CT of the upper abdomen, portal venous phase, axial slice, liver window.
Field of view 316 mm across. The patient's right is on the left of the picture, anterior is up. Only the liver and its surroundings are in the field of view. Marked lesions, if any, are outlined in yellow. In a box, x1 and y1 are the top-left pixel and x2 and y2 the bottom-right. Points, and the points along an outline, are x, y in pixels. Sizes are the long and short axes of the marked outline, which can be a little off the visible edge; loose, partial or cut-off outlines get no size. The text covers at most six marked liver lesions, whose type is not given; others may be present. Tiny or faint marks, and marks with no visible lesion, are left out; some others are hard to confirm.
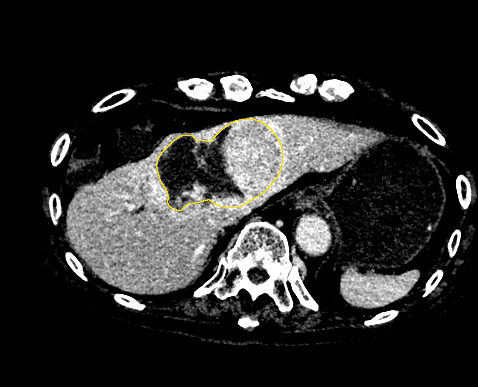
There is a hypoattenuating mass lesion in the liver, measuring about 84 x 55 mm. It measures about 110 HU against about 140 HU in the liver around it. It enhances only in part, measuring from about 25 to 170 HU.